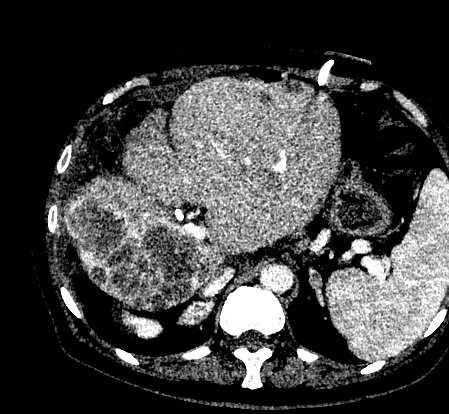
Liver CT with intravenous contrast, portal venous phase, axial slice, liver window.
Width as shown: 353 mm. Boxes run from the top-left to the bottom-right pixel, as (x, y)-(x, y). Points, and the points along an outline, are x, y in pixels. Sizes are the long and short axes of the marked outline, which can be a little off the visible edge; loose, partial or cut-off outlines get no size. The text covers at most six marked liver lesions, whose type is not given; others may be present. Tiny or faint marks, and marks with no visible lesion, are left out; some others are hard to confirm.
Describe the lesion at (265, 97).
Hypoattenuating lesion in the left liver lobe. This slice passes near its lower end.
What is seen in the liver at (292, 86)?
Poorly enhancing, hypoattenuating lesion in the left liver lobe, abutting the liver capsule, about 17 x 13 mm. It is hypoattenuating to the liver parenchyma by about 45 HU (50 versus 95 HU).
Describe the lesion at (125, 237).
Large mildly hypoattenuating mass mainly in the right lobe. It is hypoattenuating to the liver parenchyma by about 15 HU (70 versus 85 HU). It is partially enhancing, ranging from about 30 to 115 HU.